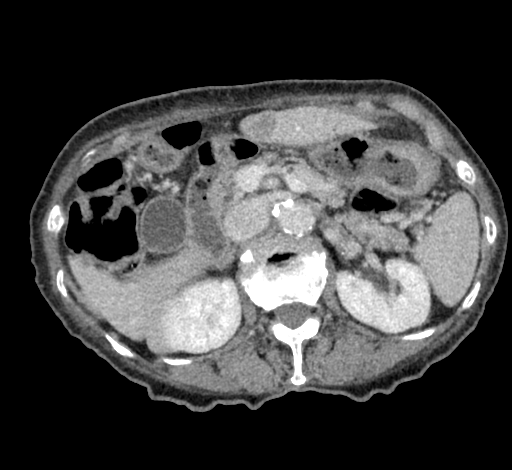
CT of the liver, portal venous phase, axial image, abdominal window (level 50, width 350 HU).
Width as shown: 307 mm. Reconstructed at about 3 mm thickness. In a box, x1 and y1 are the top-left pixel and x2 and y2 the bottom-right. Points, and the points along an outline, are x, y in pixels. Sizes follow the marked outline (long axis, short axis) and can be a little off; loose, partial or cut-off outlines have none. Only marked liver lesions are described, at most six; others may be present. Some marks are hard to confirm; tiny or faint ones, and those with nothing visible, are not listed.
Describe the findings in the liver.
A round hypoattenuating lesion is seen in the left liver lobe; it measures about 1.6 x 1.3 cm on this slice.
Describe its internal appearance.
Its attenuation is about 75 HU; the adjacent liver is about 120 HU.
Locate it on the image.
Its outline runs through 263,115 270,116 274,120 274,126 267,137 259,138 253,134 251,126 255,119.